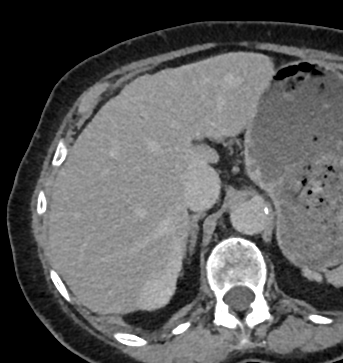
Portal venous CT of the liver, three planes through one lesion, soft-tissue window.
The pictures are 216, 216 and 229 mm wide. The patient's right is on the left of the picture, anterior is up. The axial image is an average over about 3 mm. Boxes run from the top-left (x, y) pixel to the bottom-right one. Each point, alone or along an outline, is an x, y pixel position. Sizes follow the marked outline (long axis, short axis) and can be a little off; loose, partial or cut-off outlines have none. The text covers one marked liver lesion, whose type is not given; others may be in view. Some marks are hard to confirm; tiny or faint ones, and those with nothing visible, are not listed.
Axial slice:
Oval hyperattenuating lesion in the right lobe, toward the back, about 2.5 x 1.8 cm. Its attenuation is about 110 HU; the adjacent liver is about 75 HU. Outline: 158,279 168,280 172,285 172,292 164,305 151,310 144,310 138,304 138,296 148,282.
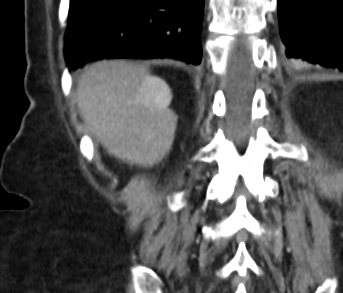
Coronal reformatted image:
2.4 x 2.0 cm. Its outline runs through 146,76 155,76 164,81 169,87 171,97 169,104 167,104 165,108 158,108 157,105 144,104 143,102 140,102 138,87 142,86 143,78.
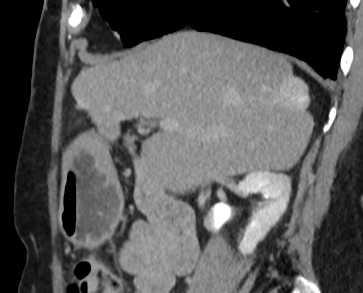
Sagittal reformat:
2.3 x 1.9 cm. Its outline runs through 289,76 300,79 307,87 309,102 306,108 297,108 296,105 281,103 282,84.
Conclusion: Oval hyperattenuating lesion in the right lobe.